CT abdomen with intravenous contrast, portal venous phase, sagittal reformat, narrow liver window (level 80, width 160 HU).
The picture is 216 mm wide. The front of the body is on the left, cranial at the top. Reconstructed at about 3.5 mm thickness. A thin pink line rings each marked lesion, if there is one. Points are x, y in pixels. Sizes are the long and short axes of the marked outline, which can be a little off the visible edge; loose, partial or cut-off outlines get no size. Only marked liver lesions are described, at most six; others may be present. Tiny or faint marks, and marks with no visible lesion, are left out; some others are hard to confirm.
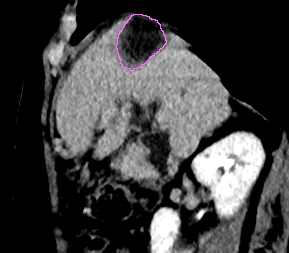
On this image: Hypoattenuating lesion in the liver, subcapsular, about 4.2 x 3.2 cm. Its attenuation is about 15 HU; the adjacent liver is about 100 HU. It is heterogeneous.
Impression: Hypoattenuating lesion in the liver, up to 4.2 cm here.